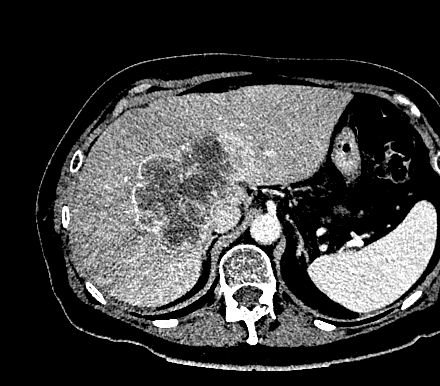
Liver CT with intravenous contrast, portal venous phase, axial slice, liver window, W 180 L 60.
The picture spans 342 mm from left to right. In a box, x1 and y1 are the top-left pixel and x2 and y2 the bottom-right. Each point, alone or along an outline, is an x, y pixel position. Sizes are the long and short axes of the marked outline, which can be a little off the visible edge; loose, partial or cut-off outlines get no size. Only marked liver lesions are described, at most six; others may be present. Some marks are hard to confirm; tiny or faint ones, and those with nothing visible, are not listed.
A large lobulated hypoattenuating lesion is seen in the liver. It is hypoattenuating to the liver parenchyma by about 30 HU (50 versus 80 HU). It enhances only in part, measuring from about 15 to 100 HU. Its outline is notched, as when neighboring lesions touch. Position: (175, 196).